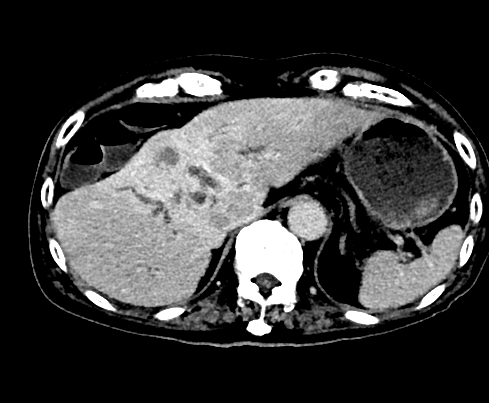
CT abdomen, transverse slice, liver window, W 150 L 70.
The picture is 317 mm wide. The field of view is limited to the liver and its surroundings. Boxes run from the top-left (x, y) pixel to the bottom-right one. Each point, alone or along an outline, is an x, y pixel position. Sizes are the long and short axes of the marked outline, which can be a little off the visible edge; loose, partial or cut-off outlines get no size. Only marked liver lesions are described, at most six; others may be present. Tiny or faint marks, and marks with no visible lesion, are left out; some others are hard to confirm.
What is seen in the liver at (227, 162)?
Lesion in the liver.
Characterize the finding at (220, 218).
Lobulated mildly hypoattenuating focal lesion in the liver. Its attenuation is about 90 HU; the adjacent liver is about 105 HU. It could be a cluster of lesions or two adjacent lesions that have merged.
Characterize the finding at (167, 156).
Rounded hypoattenuating lesion in the right lobe, about 17 x 15 mm. Its attenuation is about 70 HU; the adjacent liver is about 110 HU.